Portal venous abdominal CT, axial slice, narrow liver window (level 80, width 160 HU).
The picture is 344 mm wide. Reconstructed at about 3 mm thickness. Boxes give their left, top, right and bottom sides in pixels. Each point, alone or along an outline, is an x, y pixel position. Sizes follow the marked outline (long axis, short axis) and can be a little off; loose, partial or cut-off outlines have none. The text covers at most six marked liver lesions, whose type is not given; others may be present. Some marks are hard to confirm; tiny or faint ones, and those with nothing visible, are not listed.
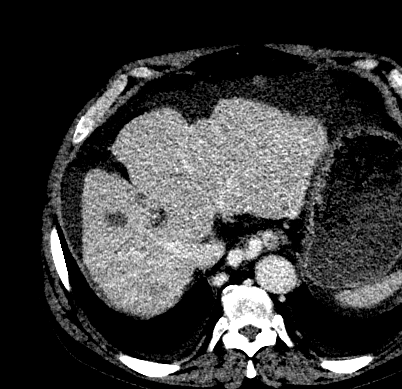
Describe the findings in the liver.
A poorly enhancing, hypoattenuating lesion is seen in the liver; it measures about 19 x 13 mm on this slice.
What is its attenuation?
It is hypoattenuating to the liver parenchyma by about 50 HU (50 versus 100 HU).
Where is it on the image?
Outline: (115, 212) (120, 212) (126, 217) (126, 222) (123, 226) (113, 226) (107, 222) (106, 215) (109, 213).